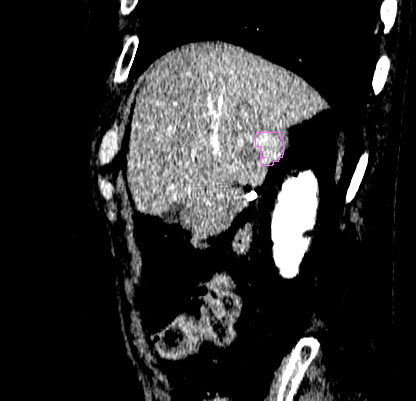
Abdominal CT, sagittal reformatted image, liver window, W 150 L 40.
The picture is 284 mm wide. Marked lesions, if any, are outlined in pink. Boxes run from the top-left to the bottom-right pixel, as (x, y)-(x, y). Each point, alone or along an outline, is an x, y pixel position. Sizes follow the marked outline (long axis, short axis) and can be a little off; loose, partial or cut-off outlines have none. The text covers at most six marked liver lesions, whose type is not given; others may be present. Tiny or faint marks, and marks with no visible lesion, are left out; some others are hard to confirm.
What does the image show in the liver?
A hyperattenuating lesion is seen in the right lobe, toward the back, subcapsular; it measures about 24 x 21 mm on this plane.
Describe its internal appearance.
Its attenuation is about 85 HU; the adjacent liver is about 55 HU.